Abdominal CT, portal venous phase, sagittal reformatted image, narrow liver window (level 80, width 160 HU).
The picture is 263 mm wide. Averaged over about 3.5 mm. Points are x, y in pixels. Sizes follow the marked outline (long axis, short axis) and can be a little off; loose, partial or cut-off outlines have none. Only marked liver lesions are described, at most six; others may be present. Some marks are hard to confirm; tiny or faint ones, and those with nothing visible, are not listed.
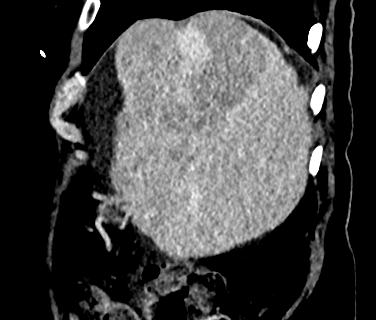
This plane shows a large hypoattenuating mass lesion in the right liver lobe. It is hypoattenuating to the liver parenchyma by about 20 HU (90 versus 110 HU). It may consist of adjoining lesions. It lies at (238, 55).